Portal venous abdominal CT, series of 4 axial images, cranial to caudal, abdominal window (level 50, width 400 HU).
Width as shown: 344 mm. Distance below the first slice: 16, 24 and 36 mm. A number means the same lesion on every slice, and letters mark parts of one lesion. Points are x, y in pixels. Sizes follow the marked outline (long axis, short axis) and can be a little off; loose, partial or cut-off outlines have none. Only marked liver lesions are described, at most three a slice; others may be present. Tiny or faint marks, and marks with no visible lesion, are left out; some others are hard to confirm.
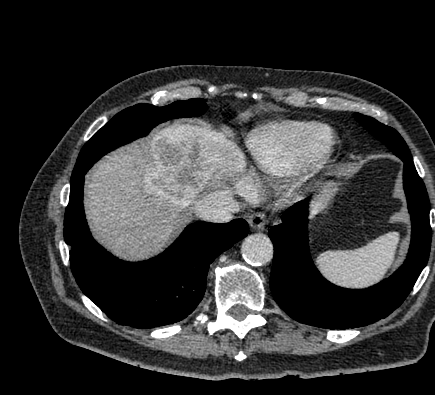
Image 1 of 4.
(1) This slice shows a lesion with heterogeneous enhancement in the liver, abutting the liver capsule, about 80 x 60 mm. It ranges from about 50 to 140 HU.
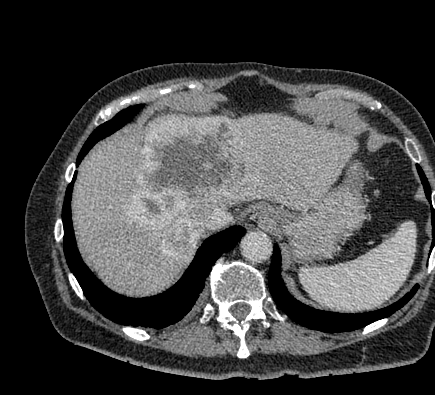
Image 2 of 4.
This slice shows two marked areas that join into one lesion outside it. (1a) Large lobulated part with heterogeneous contrast enhancement, in the liver, at (187, 158). (1b) Heterogeneously enhancing part mostly in the right hepatic lobe, at (178, 240). Part 1a is partially enhancing, ranging from about 10 to 135 HU. Its outline is notched, as when neighboring lesions touch.
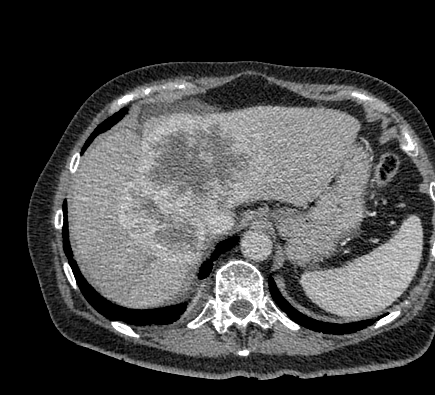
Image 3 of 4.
(1) There is a heterogeneously enhancing lesion in the liver, measuring about 118 x 84 mm. It enhances only in part, measuring from about 20 to 135 HU.
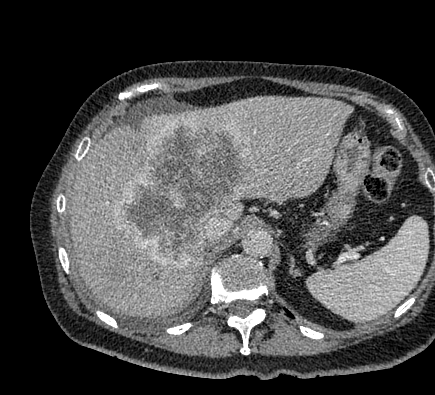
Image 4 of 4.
(1) There is a large lesion with heterogeneous contrast enhancement in the liver. It enhances only in part, measuring from about 10 to 125 HU. Position: (191, 175).
IMPRESSION: Marked liver lesions in both lobes; areas that are separate on one slice join above or below it.